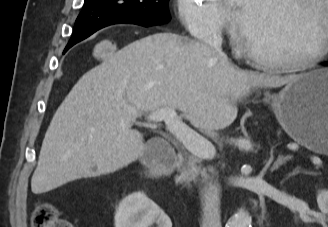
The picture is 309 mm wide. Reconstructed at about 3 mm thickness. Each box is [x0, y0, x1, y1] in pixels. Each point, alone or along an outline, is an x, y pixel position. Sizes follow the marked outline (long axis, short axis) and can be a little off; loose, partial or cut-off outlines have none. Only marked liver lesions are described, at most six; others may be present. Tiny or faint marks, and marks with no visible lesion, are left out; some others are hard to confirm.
Liver CT, portal venous phase, coronal reformat, abdominal window (level 40, width 400 HU).
Description: A hypoattenuating focal lesion is seen in the right liver lobe; it measures about 8 mm on this plane. At this size it is too small to characterize. Its outline runs through 93,164 95,164 97,166 97,170 94,172 90,170 90,166.
Summary: Hypoattenuating focal lesion in the right liver lobe, up to 8 mm here.